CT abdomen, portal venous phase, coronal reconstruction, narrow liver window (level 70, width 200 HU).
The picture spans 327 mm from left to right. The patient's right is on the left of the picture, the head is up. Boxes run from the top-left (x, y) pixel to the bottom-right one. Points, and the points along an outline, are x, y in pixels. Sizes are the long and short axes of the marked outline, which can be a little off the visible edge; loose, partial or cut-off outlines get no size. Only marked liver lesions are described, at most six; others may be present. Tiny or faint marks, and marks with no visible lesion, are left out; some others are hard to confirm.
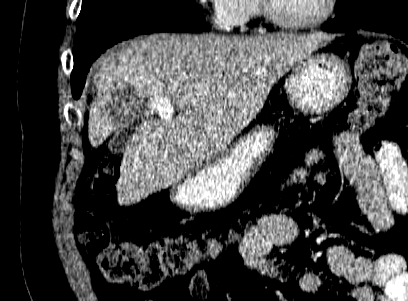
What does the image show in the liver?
Poorly enhancing, hypoattenuating lesion in the right lobe, about 37 by 30 mm.
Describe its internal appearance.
It measures about 55 HU against about 100 HU in the liver around it.
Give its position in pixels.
Position: (103, 85) to (147, 126).